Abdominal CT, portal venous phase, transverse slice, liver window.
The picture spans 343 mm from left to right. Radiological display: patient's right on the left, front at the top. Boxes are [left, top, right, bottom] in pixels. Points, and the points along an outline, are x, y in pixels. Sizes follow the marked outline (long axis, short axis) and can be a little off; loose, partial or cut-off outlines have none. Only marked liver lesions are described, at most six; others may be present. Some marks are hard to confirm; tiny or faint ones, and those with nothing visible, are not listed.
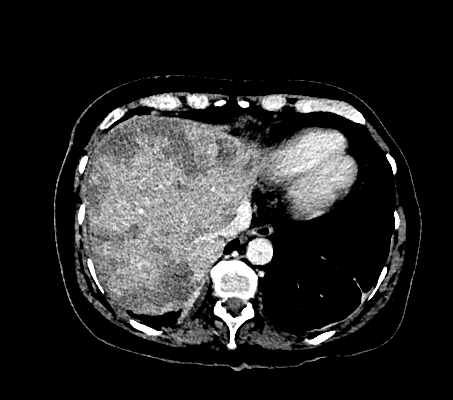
Findings: This slice shows at least six marked areas that join into one lesion outside it. (1a) Hypoattenuating part, 86 x 33 mm overall, in the liver, outline 144,118 162,118 178,122 182,126 186,135 197,145 200,150 209,157 210,164 208,168 203,173 188,178 177,167 161,158 159,144 142,144 127,160 116,158 102,158 99,155 98,150 101,142 113,131 124,124. (1b) Hypoattenuating part, mainly in the right lobe, at (162, 276). (1c) Lobulated hypoattenuating part in the right lobe, at (99, 236). (1d) Oval hypoattenuating part, 24 x 16 mm, in the left lobe, within [214, 137, 236, 167]. (1e) 20 x 14 mm hypoattenuating part in the right lobe, within [84, 180, 105, 204]. (1f) Faintly hypoattenuating part in the right liver lobe, posteriorly, at (114, 265). Part 1a is hypoattenuating to the liver parenchyma by about 25 HU (55 versus 80 HU). It could be a cluster of lesions or two adjacent lesions that have merged.